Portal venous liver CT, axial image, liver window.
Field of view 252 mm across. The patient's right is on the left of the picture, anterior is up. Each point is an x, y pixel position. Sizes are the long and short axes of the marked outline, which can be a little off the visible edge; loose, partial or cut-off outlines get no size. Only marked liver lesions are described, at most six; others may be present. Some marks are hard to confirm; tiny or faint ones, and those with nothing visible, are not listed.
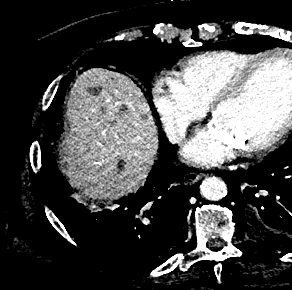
This slice shows six marked liver lesions. (1) 13 by 9 mm ovoid poorly enhancing, hypoattenuating focal lesion in the right lobe, toward the front, at (95, 90). (2) Hypoattenuating lesion, 9 by 7 mm, in the right liver lobe, at (121, 164). (3) 8 mm hypoattenuating lesion in the right hepatic lobe, at (123, 109). (4) Hypoattenuating focal lesion, in the right liver lobe, at (112, 122). This slice passes near its upper end. (5) Hypoattenuating lesion, in the liver, at (145, 116). This slice passes near its upper end. (6) 4 mm hypoattenuating lesion in the right liver lobe, at (102, 109). Lesion 6 is too small to characterize. Lesion 1 is hypoattenuating to the liver parenchyma by about 50 HU (60 versus 110 HU).